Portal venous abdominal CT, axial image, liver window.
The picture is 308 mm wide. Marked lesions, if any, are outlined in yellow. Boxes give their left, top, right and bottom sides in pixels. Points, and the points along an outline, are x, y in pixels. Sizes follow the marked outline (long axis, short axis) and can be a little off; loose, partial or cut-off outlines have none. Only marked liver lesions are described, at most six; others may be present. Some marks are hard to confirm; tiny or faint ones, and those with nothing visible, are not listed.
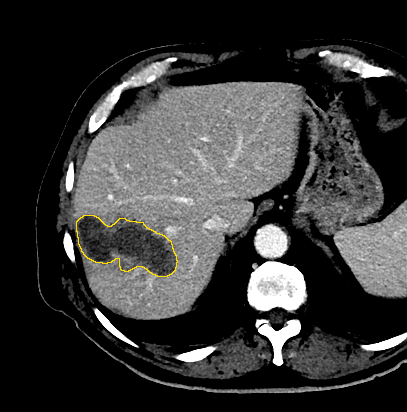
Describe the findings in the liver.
Hypoattenuating, poorly enhancing lesion in the right hepatic lobe, about 8.2 x 3.8 cm.
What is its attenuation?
Its attenuation is about 35 HU; the adjacent liver is about 85 HU.